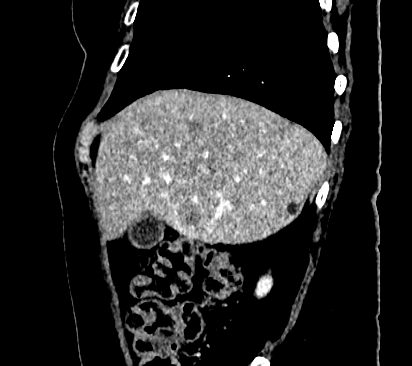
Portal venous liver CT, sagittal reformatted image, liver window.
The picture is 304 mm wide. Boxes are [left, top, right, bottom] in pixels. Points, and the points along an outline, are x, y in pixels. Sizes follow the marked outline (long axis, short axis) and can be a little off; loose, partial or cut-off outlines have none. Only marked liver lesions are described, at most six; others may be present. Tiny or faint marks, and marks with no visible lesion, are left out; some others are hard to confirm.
Three focal liver lesions are marked on this plane. (1) Round hypoattenuating, poorly enhancing lesion, 12 x 11 mm, in the right hepatic lobe, outline 192,121 198,121 202,125 202,130 197,136 192,136 189,132 189,123. (2) Round poorly enhancing, hypoattenuating lesion, 11 x 10 mm, in the right hepatic lobe, outline 191,211 196,211 200,217 196,224 188,224 186,222 186,217. (3) Rounded hypoattenuating lesion, 10 x 10 mm, in the right liver lobe, posteriorly, subcapsular, outline 291,202 295,202 299,206 299,210 295,214 291,214 288,212 287,207. Lesion 1 is hypoattenuating to the liver parenchyma by about 30 HU (60 versus 90 HU).